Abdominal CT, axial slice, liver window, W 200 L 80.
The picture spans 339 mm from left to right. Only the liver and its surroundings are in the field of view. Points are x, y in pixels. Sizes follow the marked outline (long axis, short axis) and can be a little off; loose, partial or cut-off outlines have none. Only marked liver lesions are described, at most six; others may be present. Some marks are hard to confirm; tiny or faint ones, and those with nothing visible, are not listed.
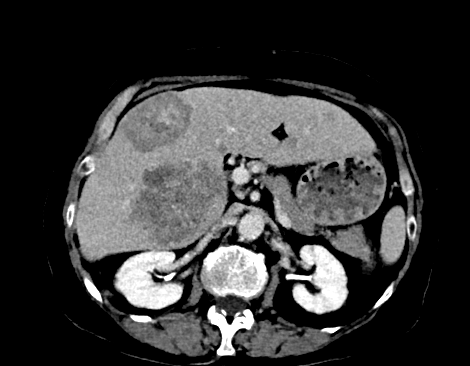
FINDINGS: One marked liver lesion appears as two separate parts on this slice. (1a) 7.2 x 5.8 cm hypoattenuating part in the liver, at (173, 202). (1b) 5.3 x 3.5 cm oval mildly hypoattenuating part in the liver, at (159, 122). Part 1a is hypoattenuating to the liver parenchyma by about 25 HU (75 versus 100 HU).